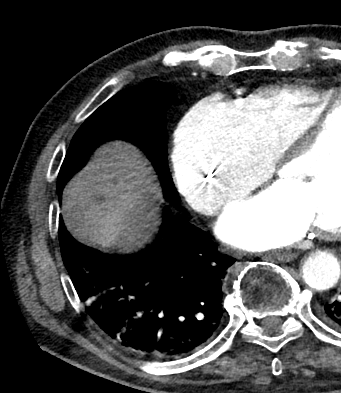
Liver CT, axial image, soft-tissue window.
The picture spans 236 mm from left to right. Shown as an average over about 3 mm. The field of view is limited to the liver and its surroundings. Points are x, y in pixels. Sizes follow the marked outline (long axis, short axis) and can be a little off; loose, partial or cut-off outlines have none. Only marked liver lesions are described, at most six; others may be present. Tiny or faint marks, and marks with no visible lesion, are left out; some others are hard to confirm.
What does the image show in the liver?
Hypoattenuating lesion in the right lobe, about 0.7 cm. At this size it is too small to characterize.
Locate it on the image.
Location on the image: (98, 198).